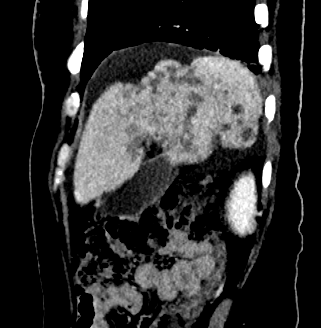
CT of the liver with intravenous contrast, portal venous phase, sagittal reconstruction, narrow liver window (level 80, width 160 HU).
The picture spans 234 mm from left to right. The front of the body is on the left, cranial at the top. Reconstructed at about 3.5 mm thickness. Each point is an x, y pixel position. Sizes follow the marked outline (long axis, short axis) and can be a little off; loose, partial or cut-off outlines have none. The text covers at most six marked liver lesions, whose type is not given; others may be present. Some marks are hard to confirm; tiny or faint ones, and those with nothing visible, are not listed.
FINDINGS: There are at least nine marked areas on this plane; they are parts of at least three liver lesions. (1a) Faintly hypoattenuating part, in the right lobe, at (164, 85). (1b) Hypoattenuating part, in the right lobe, at (188, 110). (2) 1.1 x 1.0 cm poorly enhancing, hypoattenuating lesion in the right hepatic lobe, toward the back, at (246, 134). (1c) Hypoattenuating part, in the right liver lobe, at (133, 152). (3a) 0.8 cm hypoattenuating part in the right liver lobe, toward the back, at (237, 109). (3b) Hypoattenuating part in the right lobe, toward the back, at (217, 140). Part 1a measures about 85 HU against about 100 HU in the liver around it. It could be a cluster of lesions or two adjacent lesions that have merged.
Summary: Multiple liver lesions in the right lobe. All are hypoattenuating to the liver.